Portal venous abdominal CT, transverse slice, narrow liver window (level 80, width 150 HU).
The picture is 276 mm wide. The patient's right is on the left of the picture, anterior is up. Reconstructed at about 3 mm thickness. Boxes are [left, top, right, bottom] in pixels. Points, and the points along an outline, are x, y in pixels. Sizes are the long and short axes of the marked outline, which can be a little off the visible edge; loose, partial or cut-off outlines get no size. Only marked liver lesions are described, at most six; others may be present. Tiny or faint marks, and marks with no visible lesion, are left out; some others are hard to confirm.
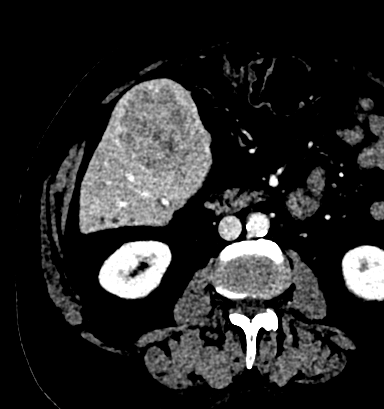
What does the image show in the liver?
An oval mildly hypoattenuating mass is seen in the liver; it measures about 7.2 x 5.2 cm on this slice.
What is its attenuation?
It is hypoattenuating to the liver parenchyma by about 15 HU (85 versus 100 HU).
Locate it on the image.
Its bounding box is [118, 83, 195, 177].